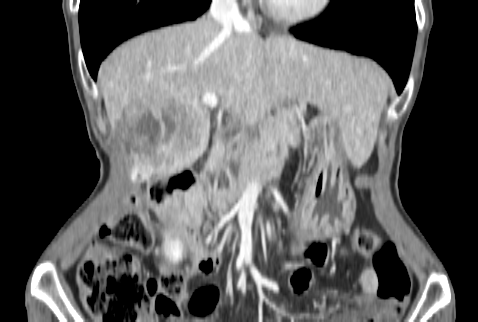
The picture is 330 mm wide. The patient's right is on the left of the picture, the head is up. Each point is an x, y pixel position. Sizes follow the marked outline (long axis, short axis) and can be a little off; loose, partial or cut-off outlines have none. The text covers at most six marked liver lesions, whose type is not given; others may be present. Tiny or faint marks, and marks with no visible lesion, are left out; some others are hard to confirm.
CT of the upper abdomen, coronal reformat, soft-tissue window.
This plane shows a round hypoattenuating lesion in the right hepatic lobe, about 60 x 51 mm. Its attenuation is about 90 HU; the adjacent liver is about 135 HU. Its attenuation is heterogeneous, from about 35 to 130 HU.